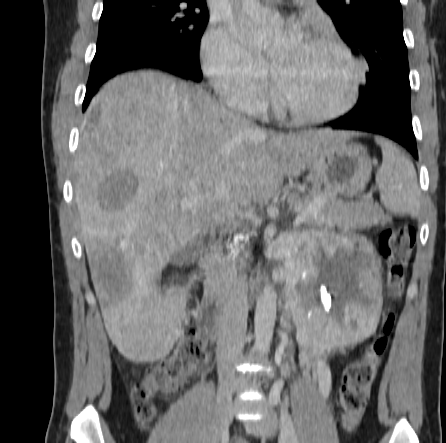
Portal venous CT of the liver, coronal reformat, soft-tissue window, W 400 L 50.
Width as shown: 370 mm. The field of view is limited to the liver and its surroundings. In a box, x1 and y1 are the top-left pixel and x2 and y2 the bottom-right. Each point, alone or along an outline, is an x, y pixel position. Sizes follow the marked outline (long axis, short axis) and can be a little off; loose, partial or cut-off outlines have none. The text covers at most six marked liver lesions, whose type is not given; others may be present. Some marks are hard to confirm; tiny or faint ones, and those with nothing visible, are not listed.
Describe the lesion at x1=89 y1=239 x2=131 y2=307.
Hypoattenuating, poorly enhancing mass in the right hepatic lobe, abutting the liver capsule, about 60 x 31 mm. It is hypoattenuating to the liver parenchyma by about 45 HU (55 versus 100 HU).
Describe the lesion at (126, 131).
Large lesion with heterogeneous contrast enhancement in the right liver lobe. Its values run from about 50 to 105 HU.